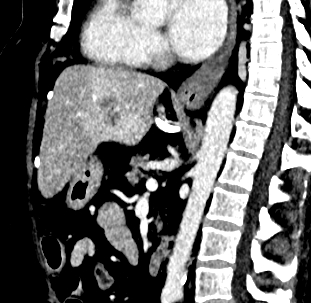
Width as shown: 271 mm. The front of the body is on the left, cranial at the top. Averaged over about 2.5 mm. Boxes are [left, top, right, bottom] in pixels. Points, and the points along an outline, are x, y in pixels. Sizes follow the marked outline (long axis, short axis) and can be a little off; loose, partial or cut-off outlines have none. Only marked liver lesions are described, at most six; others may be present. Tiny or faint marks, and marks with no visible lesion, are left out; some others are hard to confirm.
Portal venous CT of the liver, sagittal reformatted image, narrow liver window (level 70, width 160 HU).
Description: This plane shows a hypoattenuating lesion in the left lobe, about 2.6 x 1.5 cm. It measures about 75 HU against about 105 HU in the liver around it. Position: [99, 98, 119, 125].
Conclusion: Hypoattenuating lesion in the left lobe, 2.6 cm on this plane.